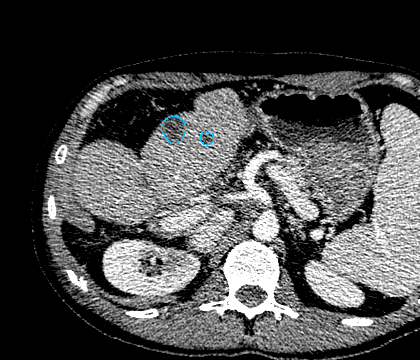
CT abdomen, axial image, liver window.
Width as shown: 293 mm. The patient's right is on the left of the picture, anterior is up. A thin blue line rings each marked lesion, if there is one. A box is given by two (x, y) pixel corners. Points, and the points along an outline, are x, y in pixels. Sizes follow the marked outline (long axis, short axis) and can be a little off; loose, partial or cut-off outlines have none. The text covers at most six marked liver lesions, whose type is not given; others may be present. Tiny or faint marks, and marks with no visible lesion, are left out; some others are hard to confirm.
FINDINGS: Two focal liver lesions are marked on this slice. (1) Hypoattenuating lesion, 18 by 16 mm, in the liver, subcapsular, at (173, 128). (2) 9 mm hypoattenuating lesion in the liver, at (206, 138). Lesion 1 is hypoattenuating to the liver parenchyma by about 50 HU (40 versus 90 HU).
Summary: Multiple liver lesions, up to 1.8 cm here.